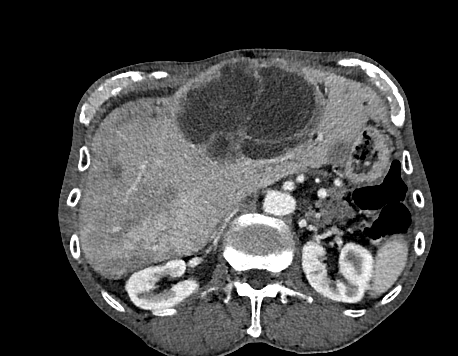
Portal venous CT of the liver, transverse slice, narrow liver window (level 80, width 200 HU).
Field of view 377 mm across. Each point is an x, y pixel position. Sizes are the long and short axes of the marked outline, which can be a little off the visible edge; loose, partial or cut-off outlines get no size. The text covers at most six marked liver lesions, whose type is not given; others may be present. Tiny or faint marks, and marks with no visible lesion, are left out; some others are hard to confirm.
Description: This slice shows at least three marked liver lesions. (1) Ovoid hypoattenuating mass lesion, 120 by 80 mm, mainly in the left lobe, at (247, 111). (2) Rounded hypoattenuating focal lesion, in the left liver lobe, at (339, 153). This slice passes near its lower end. (3) Hypoattenuating lesion in the right lobe, at (116, 170). Lesion 1's attenuation is about 30 HU; the adjacent liver is about 90 HU.
Impression: Multiple liver lesions in both lobes, up to 12.0 cm here. All are hypoattenuating to the liver.